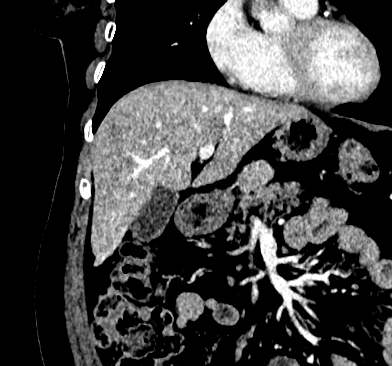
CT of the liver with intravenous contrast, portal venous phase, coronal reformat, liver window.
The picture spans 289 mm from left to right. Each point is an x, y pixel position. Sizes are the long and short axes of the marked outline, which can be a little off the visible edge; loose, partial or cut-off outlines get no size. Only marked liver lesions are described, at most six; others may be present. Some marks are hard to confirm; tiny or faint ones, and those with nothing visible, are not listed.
Findings: Hypoattenuating lesion in the liver. It is hypoattenuating to the liver parenchyma by about 20 HU (75 versus 95 HU). Position: (217, 125).
Summary: Hypoattenuating lesion in the liver.